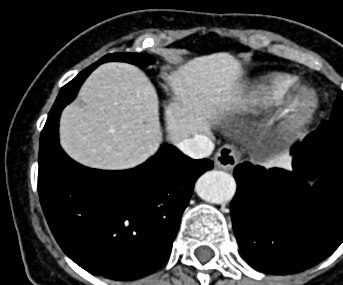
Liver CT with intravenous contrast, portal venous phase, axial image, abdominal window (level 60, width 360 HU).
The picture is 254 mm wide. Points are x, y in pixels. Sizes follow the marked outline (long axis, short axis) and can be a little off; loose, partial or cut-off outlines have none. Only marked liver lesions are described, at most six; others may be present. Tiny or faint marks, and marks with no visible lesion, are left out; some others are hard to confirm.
FINDINGS: This slice shows a hypoattenuating lesion in the liver, about 4 mm. It is too small to characterize. It lies at (145, 122).
Impression: Hypoattenuating lesion in the liver, 4 mm on this slice.